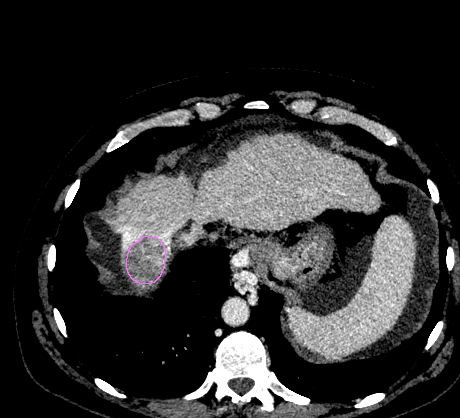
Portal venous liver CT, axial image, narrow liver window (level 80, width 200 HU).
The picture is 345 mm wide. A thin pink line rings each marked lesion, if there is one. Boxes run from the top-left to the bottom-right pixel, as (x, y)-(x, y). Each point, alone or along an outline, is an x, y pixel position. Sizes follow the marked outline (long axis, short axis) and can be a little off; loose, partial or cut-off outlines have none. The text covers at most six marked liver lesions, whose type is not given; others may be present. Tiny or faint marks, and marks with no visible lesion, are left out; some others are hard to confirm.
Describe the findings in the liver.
This slice shows a hypoattenuating mass lesion mostly in the right hepatic lobe, about 35 by 28 mm.
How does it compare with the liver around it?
It is hypoattenuating to the liver parenchyma by about 30 HU (80 versus 110 HU).